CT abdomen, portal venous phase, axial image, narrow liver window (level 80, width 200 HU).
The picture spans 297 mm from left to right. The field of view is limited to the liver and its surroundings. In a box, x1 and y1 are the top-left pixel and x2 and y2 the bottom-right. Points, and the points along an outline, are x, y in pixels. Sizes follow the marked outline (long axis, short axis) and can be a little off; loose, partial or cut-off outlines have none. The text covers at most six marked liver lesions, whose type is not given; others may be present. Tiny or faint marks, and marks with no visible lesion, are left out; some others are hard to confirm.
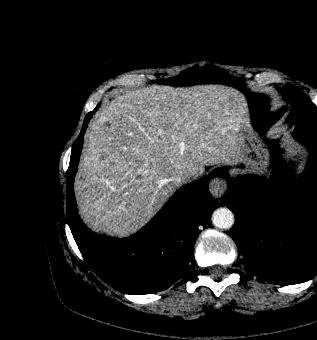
Description: Two focal liver lesions are marked on this slice. (1) Hypoattenuating lesion, 6 mm, in the right liver lobe, anteriorly, within x1=105 y1=122 x2=110 y2=126. (2) Hypoattenuating focal lesion, in the right hepatic lobe, at (103, 157). It is larger on the slices below. Lesion 1 is too small to characterize.
Impression: Multiple liver lesions in the right lobe, up to 6 mm here.